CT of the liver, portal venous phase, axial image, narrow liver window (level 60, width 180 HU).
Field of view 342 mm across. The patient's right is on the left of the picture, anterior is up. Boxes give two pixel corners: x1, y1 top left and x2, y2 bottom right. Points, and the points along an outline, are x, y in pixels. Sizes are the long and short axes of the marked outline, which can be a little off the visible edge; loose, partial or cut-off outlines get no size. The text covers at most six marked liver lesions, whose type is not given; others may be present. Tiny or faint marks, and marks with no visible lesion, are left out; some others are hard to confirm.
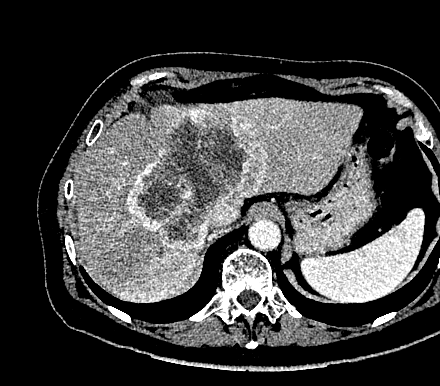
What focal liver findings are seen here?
This slice shows a large lobulated hypoattenuating lesion in the liver.
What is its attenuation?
It is hypoattenuating to the liver parenchyma by about 40 HU (40 versus 80 HU). It is partially enhancing, ranging from about 10 to 105 HU. Its outline is notched, as when neighboring lesions touch.
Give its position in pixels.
Location on the image: (203, 163).